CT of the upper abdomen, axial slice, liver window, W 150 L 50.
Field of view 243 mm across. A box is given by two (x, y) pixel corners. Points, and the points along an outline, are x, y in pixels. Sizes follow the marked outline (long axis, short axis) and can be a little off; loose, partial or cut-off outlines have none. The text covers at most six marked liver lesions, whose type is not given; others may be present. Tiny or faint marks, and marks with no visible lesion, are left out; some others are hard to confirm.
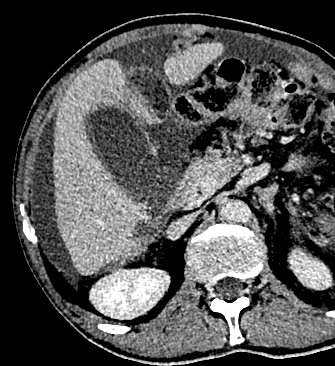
- Findings: A rounded hypoattenuating lesion is seen in the right hepatic lobe; it measures about 18 by 17 mm on this slice.
- Appearance: It is hypoattenuating to the liver parenchyma by about 40 HU (30 versus 70 HU).
- Position: (133, 221)-(156, 244).
- Impression: Rounded hypoattenuating lesion in the right hepatic lobe, 1.8 cm on this slice.